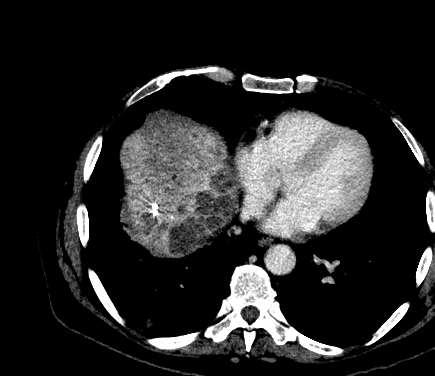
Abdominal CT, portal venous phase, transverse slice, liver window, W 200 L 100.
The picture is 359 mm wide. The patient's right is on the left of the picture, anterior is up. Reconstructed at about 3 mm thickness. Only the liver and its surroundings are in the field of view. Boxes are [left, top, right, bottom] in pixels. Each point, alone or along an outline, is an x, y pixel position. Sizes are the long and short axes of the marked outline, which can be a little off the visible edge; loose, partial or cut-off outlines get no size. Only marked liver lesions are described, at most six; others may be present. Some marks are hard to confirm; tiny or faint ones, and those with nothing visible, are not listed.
Description: One marked liver lesion appears as two separate parts on this slice. (1a) Large mildly hypoattenuating part, mainly in the right lobe, subcapsular, at (168, 211). (1b) Hypoattenuating part in the left liver lobe, at (218, 150). Part 1a's attenuation is about 85 HU; the adjacent liver is about 100 HU. Its attenuation is heterogeneous, from about 35 to 125 HU. A markedly hyperattenuating focus of over 1000 HU lies within it at (154, 205).